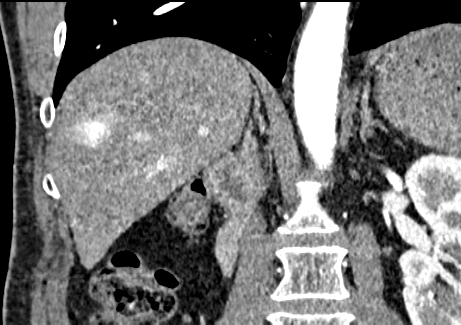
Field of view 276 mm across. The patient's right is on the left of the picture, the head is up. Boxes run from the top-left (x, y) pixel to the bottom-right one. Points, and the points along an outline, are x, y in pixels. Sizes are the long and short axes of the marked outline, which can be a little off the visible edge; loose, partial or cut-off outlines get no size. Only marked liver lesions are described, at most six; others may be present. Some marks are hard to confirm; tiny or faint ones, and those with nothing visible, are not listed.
CT of the upper abdomen, coronal reformatted image, soft-tissue window, W 400 L 50.
There is a hyperattenuating lesion in the right lobe. Its attenuation is about 240 HU; the adjacent liver is about 90 HU. Position: (94, 128).